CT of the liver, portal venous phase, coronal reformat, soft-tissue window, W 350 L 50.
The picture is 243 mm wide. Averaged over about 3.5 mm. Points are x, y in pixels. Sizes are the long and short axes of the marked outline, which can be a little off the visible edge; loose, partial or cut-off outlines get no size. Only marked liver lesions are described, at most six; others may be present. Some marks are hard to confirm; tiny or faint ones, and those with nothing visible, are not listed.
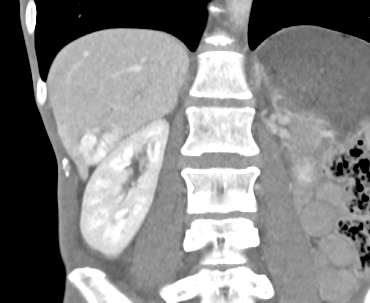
- Findings: This plane shows a hyperattenuating lesion in the right lobe, about 34 by 22 mm.
- Appearance: It measures about 175 HU against about 125 HU in the liver around it. It shows heterogeneous contrast enhancement, from about 120 to 210 HU.
- Impression: Hyperattenuating lesion in the right lobe, 3.4 cm on this plane.